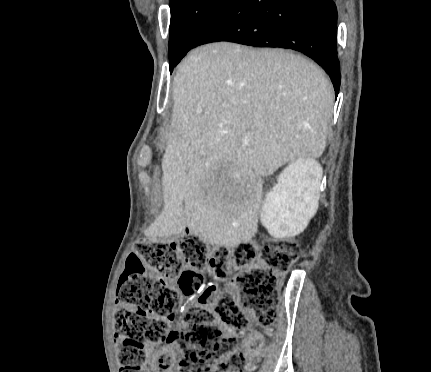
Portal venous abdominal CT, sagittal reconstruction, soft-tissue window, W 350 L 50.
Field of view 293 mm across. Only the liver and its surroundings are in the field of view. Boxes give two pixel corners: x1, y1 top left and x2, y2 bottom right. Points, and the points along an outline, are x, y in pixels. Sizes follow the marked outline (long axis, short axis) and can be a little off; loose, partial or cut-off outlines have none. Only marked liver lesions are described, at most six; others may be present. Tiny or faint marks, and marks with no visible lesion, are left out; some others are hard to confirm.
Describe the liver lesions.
Rounded hypoattenuating lesion in the right lobe, about 4.0 x 4.0 cm.
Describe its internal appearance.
Its attenuation is about 85 HU; the adjacent liver is about 110 HU.
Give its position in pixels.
Location on the image: x1=198 y1=161 x2=255 y2=217.